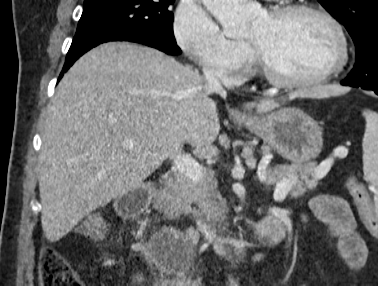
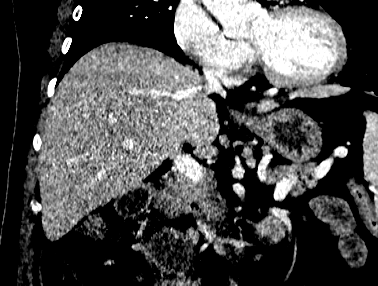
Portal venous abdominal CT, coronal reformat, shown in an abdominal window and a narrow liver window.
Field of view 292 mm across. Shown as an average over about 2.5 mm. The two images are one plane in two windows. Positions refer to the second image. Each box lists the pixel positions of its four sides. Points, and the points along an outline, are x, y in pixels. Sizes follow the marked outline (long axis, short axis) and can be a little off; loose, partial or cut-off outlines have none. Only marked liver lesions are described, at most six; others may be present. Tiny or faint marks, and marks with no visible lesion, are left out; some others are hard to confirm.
Findings: This plane shows a round hypoattenuating focal lesion in the left lobe, subcapsular, about 10 x 8 mm. It is hypoattenuating to the liver parenchyma by about 65 HU (20 versus 85 HU). Its edge follows (279, 94) (287, 94) (288, 100) (286, 102) (278, 102) (277, 98) (279, 97).
Summary: Round hypoattenuating focal lesion, 1.0 cm, in the left lobe.